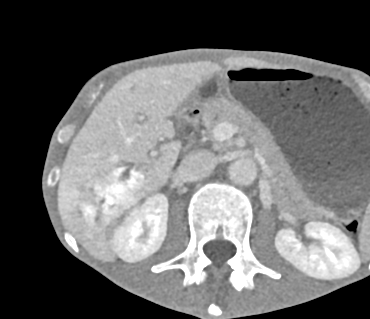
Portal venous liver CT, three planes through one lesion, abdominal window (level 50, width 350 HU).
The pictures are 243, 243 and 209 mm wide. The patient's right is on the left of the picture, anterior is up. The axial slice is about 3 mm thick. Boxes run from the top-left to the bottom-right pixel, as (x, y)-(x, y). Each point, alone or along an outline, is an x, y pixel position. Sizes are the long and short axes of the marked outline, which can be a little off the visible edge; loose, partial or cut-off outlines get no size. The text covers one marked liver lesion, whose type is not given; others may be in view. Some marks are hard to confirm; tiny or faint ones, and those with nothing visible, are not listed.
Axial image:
An ovoid heterogeneous lesion is seen in the right lobe; it measures about 4.8 x 3.2 cm on this slice. Its attenuation is heterogeneous, from about 110 to 225 HU. Its bounding box is (79, 168)-(147, 226).
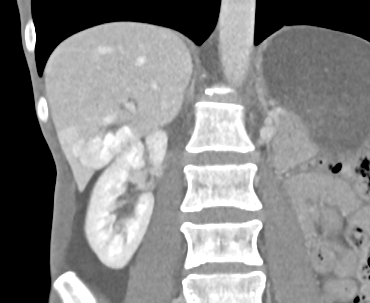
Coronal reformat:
4.6 x 2.5 cm. It lies within (71, 125)-(138, 167).
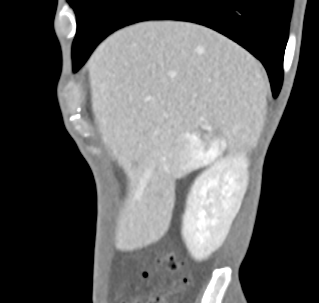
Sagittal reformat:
It lies at (200, 147).
IMPRESSION: Ovoid heterogeneous lesion in the right lobe.